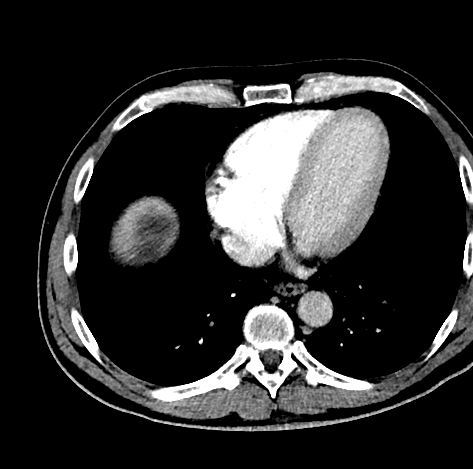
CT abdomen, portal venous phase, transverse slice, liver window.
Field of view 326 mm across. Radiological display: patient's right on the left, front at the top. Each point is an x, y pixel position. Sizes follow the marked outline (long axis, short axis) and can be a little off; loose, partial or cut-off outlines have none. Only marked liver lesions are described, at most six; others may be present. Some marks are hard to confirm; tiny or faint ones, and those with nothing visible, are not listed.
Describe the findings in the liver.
Oval hypoattenuating lesion in the right liver lobe. This slice passes near its upper end.
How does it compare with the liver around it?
It measures about 25 HU against about 75 HU in the liver around it.
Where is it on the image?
Position: (151, 231).